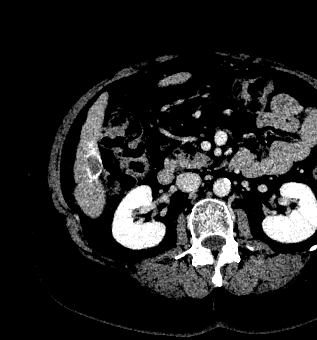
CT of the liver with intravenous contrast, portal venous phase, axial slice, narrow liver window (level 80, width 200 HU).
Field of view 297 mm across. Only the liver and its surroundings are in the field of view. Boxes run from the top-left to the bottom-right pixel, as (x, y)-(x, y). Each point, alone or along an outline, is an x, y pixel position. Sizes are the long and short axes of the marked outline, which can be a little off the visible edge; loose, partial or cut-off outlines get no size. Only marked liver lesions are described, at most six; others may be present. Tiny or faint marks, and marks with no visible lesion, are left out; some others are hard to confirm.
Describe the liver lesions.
An oval hypoattenuating focal lesion is seen in the right hepatic lobe, abutting the liver capsule; it measures about 22 by 16 mm on this slice.
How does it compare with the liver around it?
Its attenuation is about 65 HU; the adjacent liver is about 90 HU.
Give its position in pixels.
Its outline runs through (90, 154) (95, 154) (101, 163) (101, 168) (97, 175) (94, 177) (92, 177) (88, 174) (88, 169) (85, 166) (85, 161).